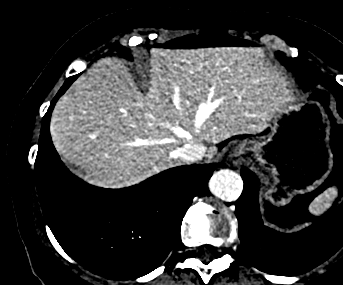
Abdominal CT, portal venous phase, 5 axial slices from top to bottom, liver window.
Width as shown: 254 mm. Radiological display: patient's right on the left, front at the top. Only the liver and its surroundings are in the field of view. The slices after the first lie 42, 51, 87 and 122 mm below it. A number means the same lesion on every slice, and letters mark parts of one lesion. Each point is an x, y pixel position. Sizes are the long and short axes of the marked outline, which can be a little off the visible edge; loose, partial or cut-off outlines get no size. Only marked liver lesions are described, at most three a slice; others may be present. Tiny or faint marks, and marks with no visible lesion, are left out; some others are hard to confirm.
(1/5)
No liver lesion is outlined on this slice. Liver attenuation is about 125 HU.
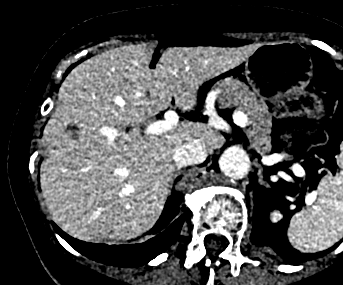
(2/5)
(1) A hypoattenuating lesion is seen in the right lobe; it measures about 12 x 10 mm on this slice. Its attenuation is about 80 HU; the adjacent liver is about 125 HU. Position: (71, 130).
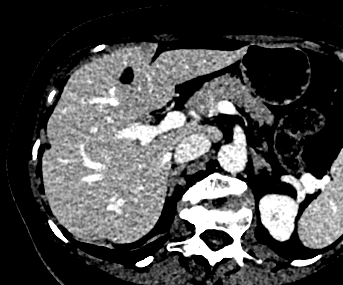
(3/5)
(2) This slice shows an oval hypoattenuating lesion in the liver, about 13 x 10 mm. It is well circumscribed. It lies at (127, 76).
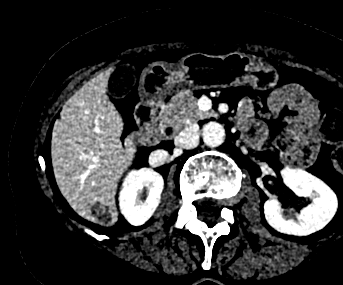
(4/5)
(3) A hypoattenuating focal lesion is seen in the right lobe, posteriorly; it measures about 18 x 14 mm on this slice. It measures about 70 HU against about 125 HU in the liver around it.
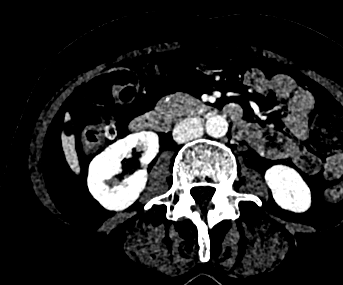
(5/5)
(4) There is an ovoid lesion in the right liver lobe, measuring about 11 x 7 mm. Position: (68, 127).
Impression: These slices show four marked liver lesions. The largest is 1.6 x 1.6 x 1.3 cm in extent (transverse x anteroposterior x craniocaudal), about 1.6 mL.